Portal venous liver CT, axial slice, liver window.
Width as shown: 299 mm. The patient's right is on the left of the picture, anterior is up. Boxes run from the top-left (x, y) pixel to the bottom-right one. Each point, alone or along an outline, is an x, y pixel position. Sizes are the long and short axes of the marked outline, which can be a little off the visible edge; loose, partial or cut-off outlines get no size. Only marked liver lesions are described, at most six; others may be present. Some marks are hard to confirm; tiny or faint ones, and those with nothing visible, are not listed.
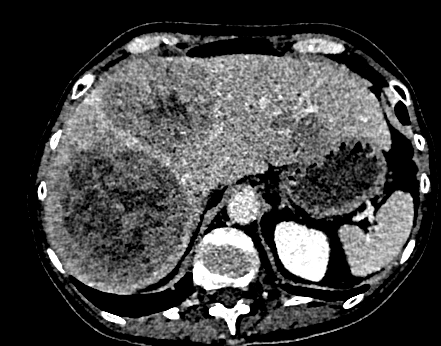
This slice shows at least three marked areas, which belong to at least two liver lesions. (1a) 102 x 87 mm round hypoattenuating part mainly in the right lobe, within (57, 136) to (188, 284). (1b) Hypoattenuating part, 78 x 63 mm, in the liver, within (102, 58) to (213, 152). (2) 44 x 30 mm hypoattenuating lesion in the left liver lobe, within (272, 114) to (331, 159). Part 1a measures about 50 HU against about 85 HU in the liver around it. It is partially enhancing, ranging from about 20 to 75 HU.